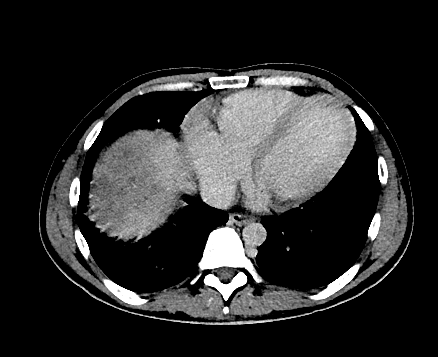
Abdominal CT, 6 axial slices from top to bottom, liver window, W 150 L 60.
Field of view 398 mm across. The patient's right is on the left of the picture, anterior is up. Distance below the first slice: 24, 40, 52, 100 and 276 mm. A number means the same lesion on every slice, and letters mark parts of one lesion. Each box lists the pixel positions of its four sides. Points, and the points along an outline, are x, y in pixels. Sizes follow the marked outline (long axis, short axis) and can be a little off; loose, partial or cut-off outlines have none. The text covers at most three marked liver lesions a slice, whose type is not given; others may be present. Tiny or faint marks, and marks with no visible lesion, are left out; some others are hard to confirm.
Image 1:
(1) This slice shows a rounded slightly hypoattenuating lesion mainly in the right lobe, about 66 by 62 mm. Its attenuation is about 55 HU; the adjacent liver is about 65 HU. Its bounding box is left=94, top=147, right=161, bottom=213.
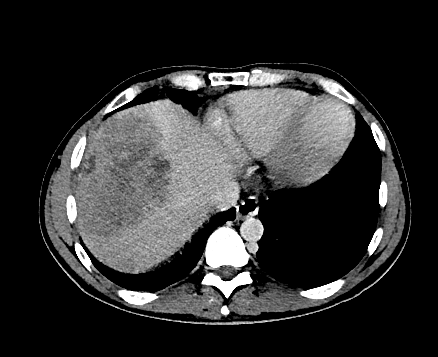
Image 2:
One marked liver lesion appears as two separate parts on this slice. (1a) Large faintly hypoattenuating part mostly in the right hepatic lobe, at (135, 180). (1b) 13 by 8 mm ovoid hypoattenuating part in the right lobe, within left=86, top=158, right=95, bottom=171. Part 1a's attenuation is about 55 HU; the adjacent liver is about 70 HU.
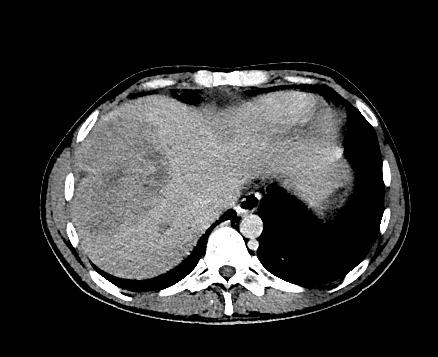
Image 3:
Two marked liver lesions are seen on this slice. (1) Oval slightly hypoattenuating lesion, 114 by 83 mm, mostly in the right hepatic lobe, within left=77, top=114, right=169, bottom=234. (2) Hypoattenuating lesion in the right hepatic lobe, at (164, 227). It is larger on the slices below. Lesion 1's attenuation is about 65 HU; the adjacent liver is about 75 HU.
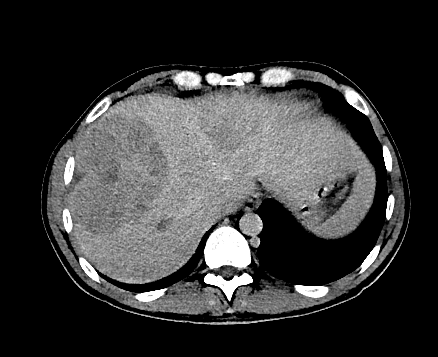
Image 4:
This slice shows three marked liver lesions. (1) 115 by 85 mm slightly hypoattenuating mass lesion mainly in the right lobe, within left=72, top=112, right=168, bottom=234. (3) Lobulated almost isoattenuating lesion, in the left lobe, at (227, 130). (2) Ovoid hypoattenuating focal lesion, 15 by 10 mm, in the right lobe, within left=156, top=219, right=170, bottom=231. Lesion 1 is hypoattenuating to the liver parenchyma by about 15 HU (60 versus 75 HU).
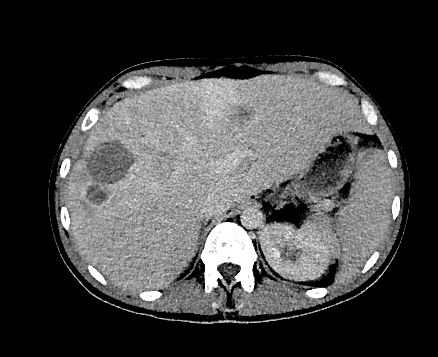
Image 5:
Two focal liver lesions are marked on this slice. (1) Large hypoattenuating mass in the right lobe, at (109, 162). It is larger on the slices above. (3) Hypoattenuating lesion in the left hepatic lobe, at (242, 113). It is larger on the slices above. Lesion 1 is hypoattenuating to the liver parenchyma by about 35 HU (45 versus 80 HU). It could be a cluster of lesions or two adjacent lesions that have merged.
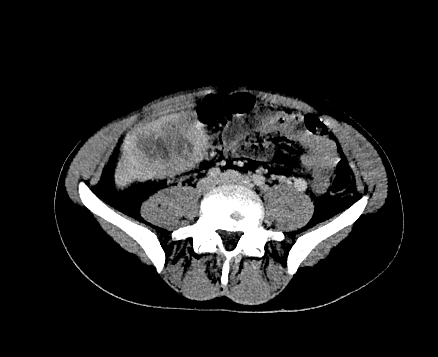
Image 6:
(4) Oval hypoattenuating mass mainly in the right lobe, about 53 by 37 mm. Its attenuation is about 50 HU; the adjacent liver is about 70 HU. Position: left=135, top=122, right=192, bottom=162.
IMPRESSION: These slices show four marked liver lesions in both lobes.